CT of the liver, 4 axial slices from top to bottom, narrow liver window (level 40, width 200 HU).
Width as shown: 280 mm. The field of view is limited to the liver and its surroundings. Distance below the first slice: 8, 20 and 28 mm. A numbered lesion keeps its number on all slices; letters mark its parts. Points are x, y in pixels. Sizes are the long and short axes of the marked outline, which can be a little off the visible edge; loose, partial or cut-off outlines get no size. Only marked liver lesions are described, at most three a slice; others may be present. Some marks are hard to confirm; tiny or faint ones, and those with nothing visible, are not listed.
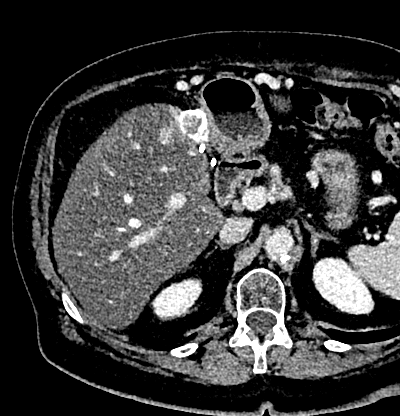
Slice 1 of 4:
(1) A hyperattenuating lesion is seen in the liver. It lies at (194, 125).
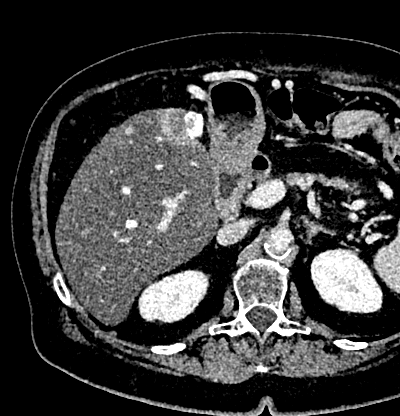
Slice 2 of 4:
(1) Focal lesion in the liver, abutting the liver capsule. It contains markedly hyperattenuating material (over 300 HU). It lies at (178, 123).
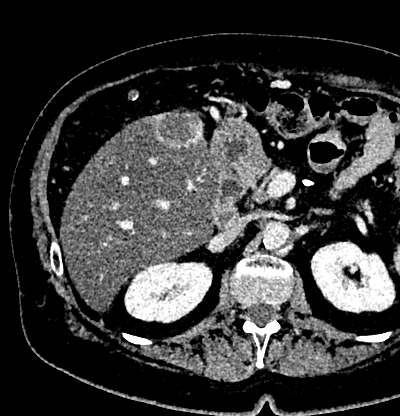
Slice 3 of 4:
(1) A nearly isoattenuating lesion is seen in the liver, subcapsular; it measures about 30 by 23 mm on this slice. Its attenuation is about 30 HU; the adjacent liver is about 25 HU.
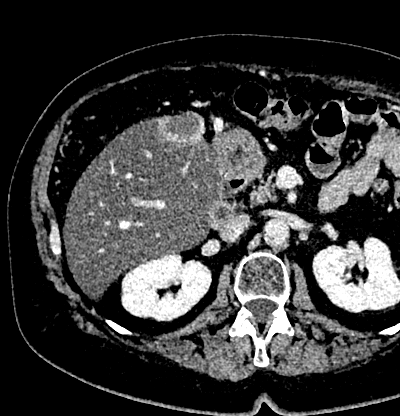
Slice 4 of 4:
(1) A heterogeneous lesion is seen in the liver, subcapsular. It is heterogeneous, ranging from about 20 to 80 HU. It lies at (180, 126).
Impression: The scan holds one marked liver lesion.